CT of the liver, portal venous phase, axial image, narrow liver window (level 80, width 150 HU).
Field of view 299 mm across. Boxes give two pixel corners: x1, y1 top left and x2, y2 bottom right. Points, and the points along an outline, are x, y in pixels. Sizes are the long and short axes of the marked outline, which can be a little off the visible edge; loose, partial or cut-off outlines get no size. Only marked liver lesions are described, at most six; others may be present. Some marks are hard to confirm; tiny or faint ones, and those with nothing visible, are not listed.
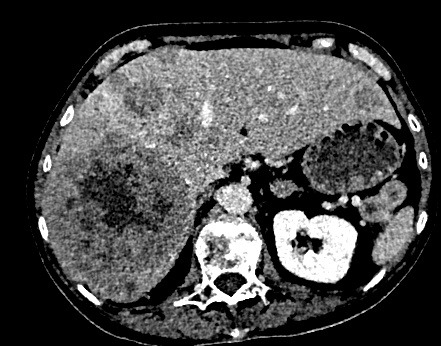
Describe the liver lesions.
There are at least six marked areas on this slice; they are parts of at least four liver lesions. (1a) 110 x 93 mm hypoattenuating part mainly in the right lobe, outline 109,134 152,152 186,187 187,210 167,257 148,271 132,273 120,265 111,272 115,280 129,277 136,281 137,287 131,294 122,289 111,292 80,271 74,264 70,243 60,237 53,223 59,185 67,162 97,149. (1b) Lobulated hypoattenuating part in the liver, 40 x 26 mm overall, outline 115,72 121,73 130,84 153,84 159,89 162,101 155,114 148,117 138,117 124,109 122,91 111,81 111,76. (1c) 22 x 16 mm ovoid hypoattenuating part in the liver, outline 182,118 192,120 196,126 196,130 193,137 189,141 179,145 173,145 167,140 167,138 174,131 177,122. (2) Rounded slightly hypoattenuating lesion, 19 x 16 mm, in the left lobe, outline 365,86 375,89 379,94 381,103 373,110 366,110 358,107 354,100 355,92. (3) Hypoattenuating lesion, 10 x 8 mm, in the left hepatic lobe, outline 212,132 216,133 218,137 218,142 216,145 211,145 208,143 208,136. (4) Hypoattenuating focal lesion in the liver, at (179, 91).
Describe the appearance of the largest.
Part 1a measures about 55 HU against about 85 HU in the liver around it. It is partially enhancing, ranging from about 15 to 80 HU.